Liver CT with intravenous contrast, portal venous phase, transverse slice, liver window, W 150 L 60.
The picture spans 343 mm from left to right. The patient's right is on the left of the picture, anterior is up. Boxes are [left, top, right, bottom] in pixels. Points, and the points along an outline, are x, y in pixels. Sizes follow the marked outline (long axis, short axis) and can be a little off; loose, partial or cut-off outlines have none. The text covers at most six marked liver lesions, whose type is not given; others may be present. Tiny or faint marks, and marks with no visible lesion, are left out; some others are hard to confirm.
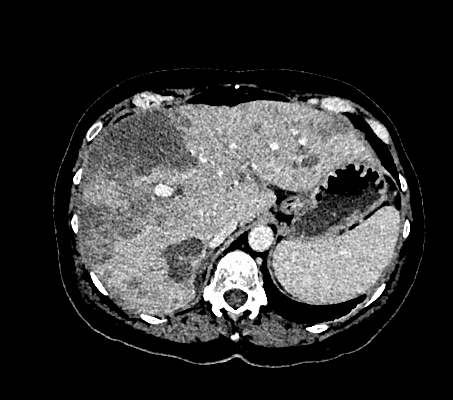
There are at least six marked areas on this slice; they are parts of at least four liver lesions. (1a) Hypoattenuating, poorly enhancing part, 85 by 51 mm, in the liver, within [86, 110, 196, 179]. (1b) Large hypoattenuating part, in the right liver lobe, at (100, 219). (1c) 37 by 28 mm oval poorly enhancing, hypoattenuating part in the liver, within [163, 238, 203, 281]. (2) Hypoattenuating lesion, in the left hepatic lobe, at (306, 159). (3) Hypoattenuating focal lesion, in the left liver lobe, at (340, 125). (4) Hypoattenuating lesion, in the right hepatic lobe, toward the back, at (135, 284). It is larger on the slices below. Part 1a measures about 40 HU against about 80 HU in the liver around it.